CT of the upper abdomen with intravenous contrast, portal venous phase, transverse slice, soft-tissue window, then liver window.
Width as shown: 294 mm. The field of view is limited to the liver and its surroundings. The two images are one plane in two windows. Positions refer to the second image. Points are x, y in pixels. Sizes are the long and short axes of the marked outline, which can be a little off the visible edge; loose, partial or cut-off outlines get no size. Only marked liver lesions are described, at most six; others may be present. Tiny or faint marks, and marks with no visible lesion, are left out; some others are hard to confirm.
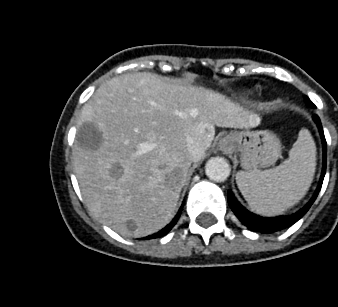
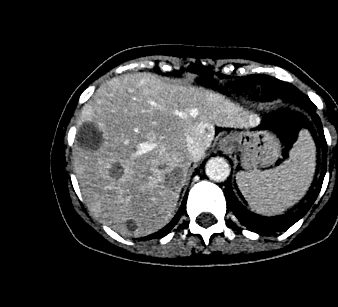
At least five marked liver lesions are seen on this slice. (1) Hypoattenuating, poorly enhancing focal lesion, 2.6 x 2.5 cm, in the right hepatic lobe, at (88, 136). (2) 2.5 x 2.1 cm hypoattenuating lesion in the liver, at (173, 178). (3) 1.4 x 1.3 cm round poorly enhancing, hypoattenuating focal lesion in the right liver lobe, at (116, 171). (4) 1.1 x 1.0 cm hypoattenuating lesion in the right liver lobe, posteriorly, at (131, 226). (5) Hyperattenuating lesion, 0.9 cm, in the left lobe, at (255, 120). At this size, lesion 5 is too small to characterize. Lesion 1 measures about 35 HU against about 85 HU in the liver around it.